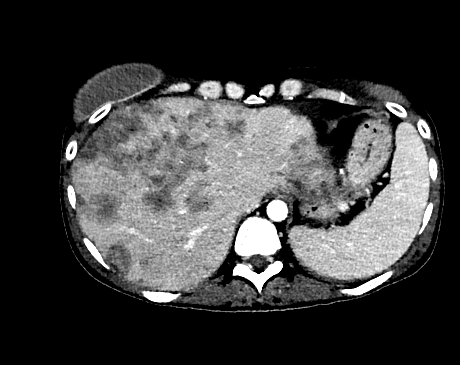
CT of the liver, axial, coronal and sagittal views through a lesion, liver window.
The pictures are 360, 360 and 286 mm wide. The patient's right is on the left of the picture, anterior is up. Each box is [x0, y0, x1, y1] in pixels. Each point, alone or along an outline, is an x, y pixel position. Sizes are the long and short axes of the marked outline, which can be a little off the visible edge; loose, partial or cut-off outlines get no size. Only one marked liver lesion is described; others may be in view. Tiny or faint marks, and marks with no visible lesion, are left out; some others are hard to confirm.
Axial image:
This slice shows a hypoattenuating lesion mostly in the right hepatic lobe, about 28 x 21 mm. Its attenuation is about 85 HU; the adjacent liver is about 105 HU. Outline: 198,180 205,180 208,183 208,190 212,197 212,203 205,210 191,212 185,204 185,199 188,194 189,187.
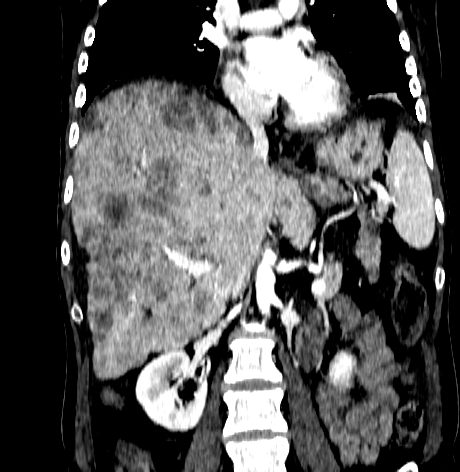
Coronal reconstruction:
Position: (199, 177).
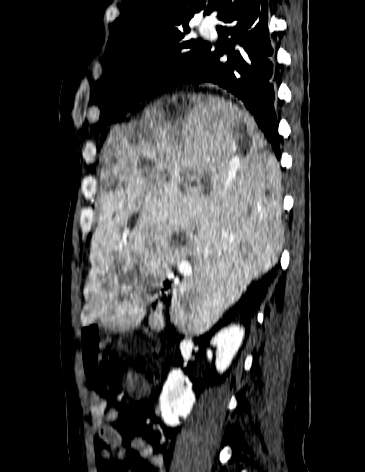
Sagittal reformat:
29 x 27 mm. Its outline runs through 190,166 206,166 206,168 209,169 211,174 212,188 208,196 198,196 197,193 181,193 179,191 178,184 180,180 181,171 183,171 184,169 189,169.
IMPRESSION: Hypoattenuating lesion mostly in the right hepatic lobe.